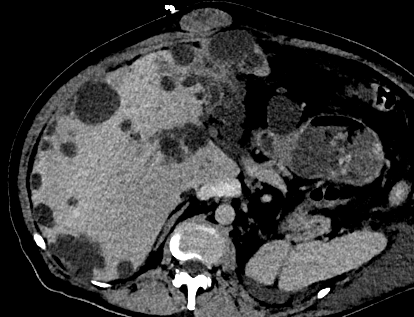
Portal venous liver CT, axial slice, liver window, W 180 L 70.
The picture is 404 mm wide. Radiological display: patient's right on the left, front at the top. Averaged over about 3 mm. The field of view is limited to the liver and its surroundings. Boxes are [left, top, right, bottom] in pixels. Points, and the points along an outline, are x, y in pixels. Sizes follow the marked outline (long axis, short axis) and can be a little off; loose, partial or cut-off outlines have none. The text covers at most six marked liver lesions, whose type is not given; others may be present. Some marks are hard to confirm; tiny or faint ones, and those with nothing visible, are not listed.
FINDINGS: This slice shows at least 14 marked areas, which belong to at least four liver lesions. (1a) Large hypoattenuating part, in the left liver lobe, abutting the liver capsule, at (216, 74). (1b) Ovoid hypoattenuating part, 56 x 42 mm, mostly in the right hepatic lobe, outline 95,81 104,82 110,85 116,92 118,96 119,103 113,113 106,119 94,124 86,123 82,121 73,112 70,112 68,114 64,113 63,112 64,105 74,97 77,90 83,84 87,82 94,82. (1c) 58 x 37 mm hypoattenuating part in the right liver lobe, posteriorly, outline 59,234 72,234 73,235 85,234 98,249 99,252 104,256 105,258 104,267 100,270 95,270 93,274 88,278 79,277 76,274 76,268 70,265 62,257 61,254 60,255 55,255 50,251 51,241. (1d) 47 x 36 mm hypoattenuating part mainly in the left lobe, outline 186,125 200,127 204,132 204,142 201,146 194,147 192,149 187,144 183,145 182,146 185,150 185,156 182,160 175,161 167,156 160,149 159,138 163,130 166,128 171,126 185,126. (1e) Hypoattenuating part, 42 x 36 mm, in the left hepatic lobe, outline 283,88 288,97 295,103 303,106 303,109 300,120 294,124 286,127 281,131 279,131 272,126 267,117 267,104 271,96 275,92. (1f) Hypoattenuating part, 26 x 18 mm, in the right liver lobe, toward the back, outline 41,204 47,206 52,212 52,216 54,221 54,225 52,227 47,227 40,225 33,216 33,212 35,208 38,205. Part 1a measures about 20 HU against about 75 HU in the liver around it. It is partially enhancing, ranging from about 0 to 60 HU. Its outline is notched, as when neighboring lesions touch.
Summary: Multiple liver lesions in both lobes. All are hypoattenuating to the liver.